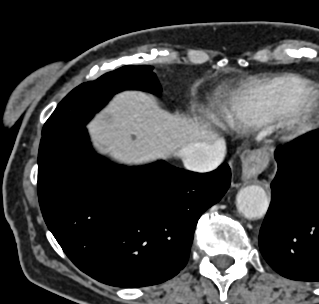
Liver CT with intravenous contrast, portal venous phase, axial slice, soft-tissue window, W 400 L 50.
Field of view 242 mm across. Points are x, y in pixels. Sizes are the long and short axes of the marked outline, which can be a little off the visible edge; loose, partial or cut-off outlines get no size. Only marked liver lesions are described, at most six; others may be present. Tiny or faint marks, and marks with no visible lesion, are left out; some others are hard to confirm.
Findings: This slice shows a hypoattenuating focal lesion in the right liver lobe, about 5 mm. At this size it is too small to characterize. Position: (133, 137).
Impression: Hypoattenuating focal lesion in the right liver lobe, up to 5 mm here.